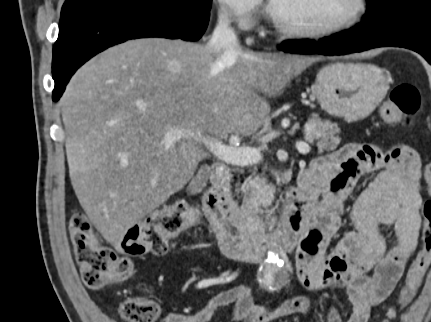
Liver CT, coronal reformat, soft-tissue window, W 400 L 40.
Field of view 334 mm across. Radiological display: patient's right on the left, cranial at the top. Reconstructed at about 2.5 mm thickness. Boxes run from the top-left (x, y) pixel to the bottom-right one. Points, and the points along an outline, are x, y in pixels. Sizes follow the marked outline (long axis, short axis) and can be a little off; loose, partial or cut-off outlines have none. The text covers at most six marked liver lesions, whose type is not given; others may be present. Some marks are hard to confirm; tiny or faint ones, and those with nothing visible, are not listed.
FINDINGS: This plane shows a hyperattenuating focal lesion in the liver, about 12 x 11 mm. It is hyperattenuating to the liver parenchyma by about 40 HU (100 versus 60 HU). Outline: 171,59 177,61 180,64 180,69 177,73 171,73 168,69 167,63.
Conclusion: Hyperattenuating focal lesion in the liver, 1.2 cm on this plane.